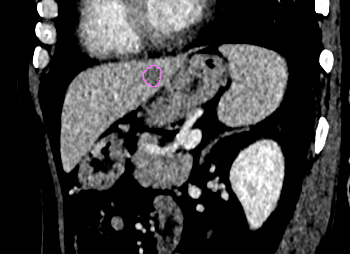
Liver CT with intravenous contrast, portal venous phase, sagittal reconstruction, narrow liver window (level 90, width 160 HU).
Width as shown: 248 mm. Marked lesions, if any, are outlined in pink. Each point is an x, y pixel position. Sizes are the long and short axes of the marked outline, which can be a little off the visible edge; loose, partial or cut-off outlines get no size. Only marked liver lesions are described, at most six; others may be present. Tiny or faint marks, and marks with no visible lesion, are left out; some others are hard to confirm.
Findings: Hypoattenuating lesion in the left liver lobe, about 1.4 x 1.1 cm. It measures about 70 HU against about 100 HU in the liver around it.
IMPRESSION: Hypoattenuating lesion in the left liver lobe, up to 1.4 cm here.